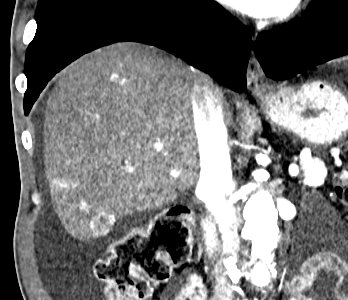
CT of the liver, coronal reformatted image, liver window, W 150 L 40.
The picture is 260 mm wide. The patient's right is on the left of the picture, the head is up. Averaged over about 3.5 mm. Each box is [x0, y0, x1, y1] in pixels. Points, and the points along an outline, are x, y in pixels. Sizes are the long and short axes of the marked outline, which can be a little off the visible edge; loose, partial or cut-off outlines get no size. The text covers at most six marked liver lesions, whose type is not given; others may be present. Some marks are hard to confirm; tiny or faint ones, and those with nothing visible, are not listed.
On this image: Two focal liver lesions are marked on this plane. (1) Hyperattenuating lesion, 19 x 15 mm, in the right liver lobe, outline 98,213 112,214 110,226 108,230 104,232 95,232 92,227 93,216 97,216. (2) Hyperattenuating lesion, 10 x 7 mm, in the right hepatic lobe, outline 79,201 88,201 87,203 90,208 81,208. Lesion 1's attenuation is about 65 HU; the adjacent liver is about 45 HU.
Impression: Two liver lesions in the right lobe, the largest 1.9 cm on this plane.